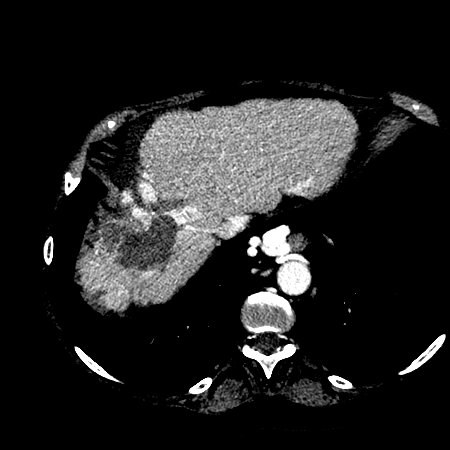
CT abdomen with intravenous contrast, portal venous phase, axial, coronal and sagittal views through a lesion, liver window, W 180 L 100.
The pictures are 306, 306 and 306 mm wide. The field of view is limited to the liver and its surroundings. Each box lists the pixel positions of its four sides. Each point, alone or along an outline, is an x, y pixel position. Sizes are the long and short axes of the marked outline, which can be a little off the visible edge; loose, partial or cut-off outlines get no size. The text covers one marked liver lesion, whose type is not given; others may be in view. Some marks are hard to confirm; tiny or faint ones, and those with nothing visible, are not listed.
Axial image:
This slice shows a hypoattenuating, poorly enhancing lesion in the right liver lobe. It measures about 60 HU against about 115 HU in the liver around it. It lies at (147, 247).
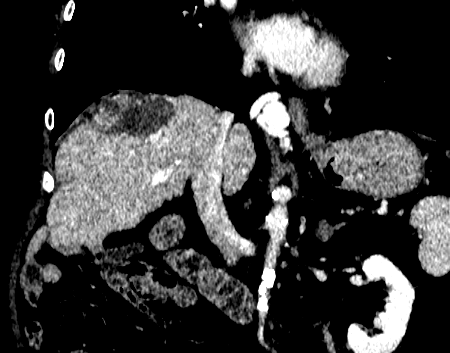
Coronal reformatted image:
Position: (140, 114).
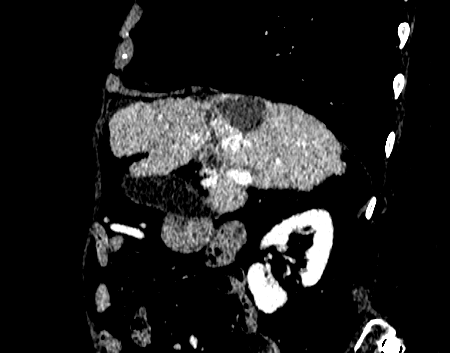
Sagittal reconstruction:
35 by 26 mm. Outline: (240, 94) (255, 94) (266, 104) (266, 115) (264, 121) (258, 128) (255, 128) (254, 130) (241, 131) (238, 128) (231, 126) (217, 112) (216, 106) (220, 100) (225, 99) (226, 97) (239, 96).
Impression: Hypoattenuating, poorly enhancing lesion in the right liver lobe.